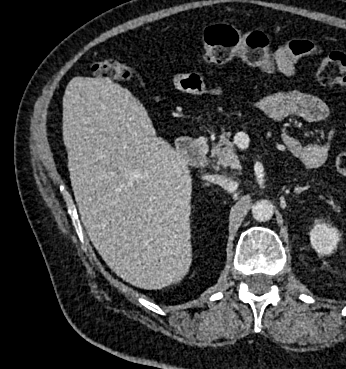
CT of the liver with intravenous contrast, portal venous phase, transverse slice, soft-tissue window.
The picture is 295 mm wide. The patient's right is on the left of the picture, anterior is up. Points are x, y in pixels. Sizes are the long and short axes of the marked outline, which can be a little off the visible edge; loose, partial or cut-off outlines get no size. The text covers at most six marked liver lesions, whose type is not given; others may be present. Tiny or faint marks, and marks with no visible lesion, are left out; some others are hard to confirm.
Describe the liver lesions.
No liver lesion is outlined on this slice. The liver measures about 90 HU.